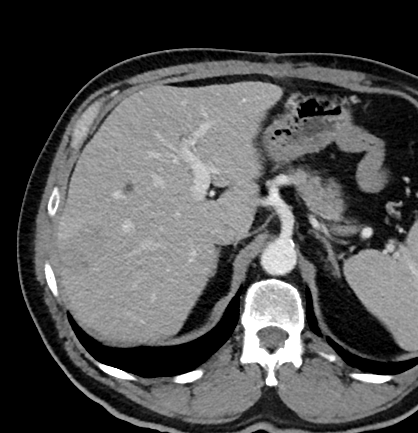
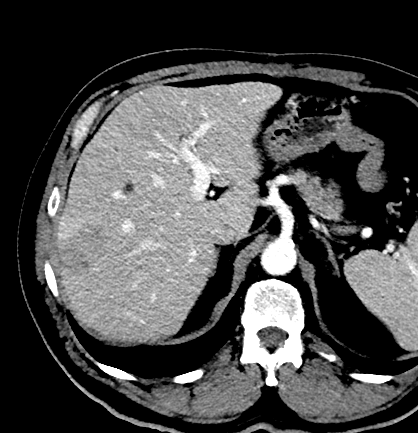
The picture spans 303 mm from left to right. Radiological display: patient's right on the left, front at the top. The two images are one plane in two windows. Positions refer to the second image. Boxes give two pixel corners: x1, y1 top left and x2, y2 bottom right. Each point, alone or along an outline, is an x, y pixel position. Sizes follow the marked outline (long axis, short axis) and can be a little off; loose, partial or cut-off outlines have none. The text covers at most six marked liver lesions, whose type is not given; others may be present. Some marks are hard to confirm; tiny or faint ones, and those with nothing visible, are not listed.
CT of the upper abdomen, axial slice, soft-tissue window, then liver window.
On this image: Two marked liver lesions are seen on this slice. (1) Mildly hypoattenuating mass lesion, in the right liver lobe, at (75, 255). (2) Hypoattenuating focal lesion, 8 mm, in the right hepatic lobe, within x1=123 y1=183 x2=133 y2=193. At this size, lesion 2 is too small to characterize. Lesion 1 measures about 75 HU against about 85 HU in the liver around it.
IMPRESSION: Two liver lesions in the right lobe on this slice.